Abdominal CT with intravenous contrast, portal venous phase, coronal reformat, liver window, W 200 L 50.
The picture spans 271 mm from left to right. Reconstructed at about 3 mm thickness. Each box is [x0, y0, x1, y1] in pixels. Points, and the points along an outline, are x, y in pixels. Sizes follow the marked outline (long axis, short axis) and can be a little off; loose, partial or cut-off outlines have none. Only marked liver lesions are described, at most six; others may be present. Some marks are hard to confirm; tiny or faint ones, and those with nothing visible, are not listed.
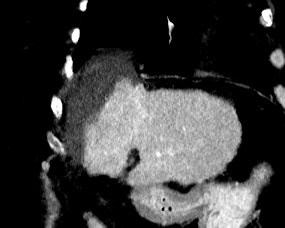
There is a large lesion mostly in the left hepatic lobe. Position: (127, 103).